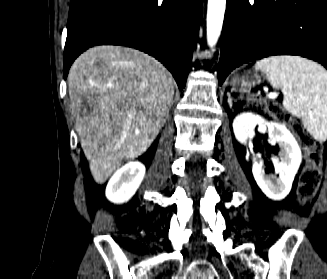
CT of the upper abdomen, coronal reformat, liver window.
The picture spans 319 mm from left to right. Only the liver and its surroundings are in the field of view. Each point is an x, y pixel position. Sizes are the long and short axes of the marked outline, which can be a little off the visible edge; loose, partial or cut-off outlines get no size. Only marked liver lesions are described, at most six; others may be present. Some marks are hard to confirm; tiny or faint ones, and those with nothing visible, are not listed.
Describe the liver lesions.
This plane shows at least five marked liver lesions. (1) Hypoattenuating lesion in the right hepatic lobe, at (88, 107). Only its margin lies in this plane. (2) Faintly hypoattenuating lesion, in the right liver lobe, at (123, 105). (3) Hypoattenuating focal lesion, in the right hepatic lobe, at (115, 130). (4) Hypoattenuating focal lesion, 10 x 7 mm, in the right liver lobe, at (140, 108). (5) 8 x 6 mm hypoattenuating focal lesion in the right lobe, at (98, 63). Lesion 5 is too small to characterize.
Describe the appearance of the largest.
Lesion 1 measures about 70 HU against about 100 HU in the liver around it.